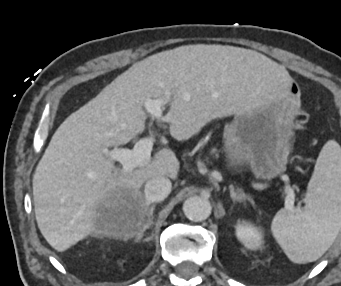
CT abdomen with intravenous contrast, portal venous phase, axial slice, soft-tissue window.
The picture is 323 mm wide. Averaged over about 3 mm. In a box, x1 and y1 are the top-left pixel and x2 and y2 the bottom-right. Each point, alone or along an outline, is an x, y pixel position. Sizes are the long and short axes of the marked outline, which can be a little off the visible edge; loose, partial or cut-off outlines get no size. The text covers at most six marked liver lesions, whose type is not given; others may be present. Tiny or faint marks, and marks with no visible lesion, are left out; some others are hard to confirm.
{"findings": "There is a poorly enhancing, hypoattenuating mass lesion in the right hepatic lobe, posteriorly, measuring about 55 by 47 mm.", "appearance": "It is hypoattenuating to the liver parenchyma by about 55 HU (35 versus 90 HU).", "position": "Its edge follows 115,187 131,188 142,197 149,220 148,223 141,231 136,232 128,236 118,236 98,230 95,228 92,220 94,207 97,202 109,190.", "impression": "Poorly enhancing, hypoattenuating mass lesion in the right hepatic lobe, 5.5 cm on this slice."}